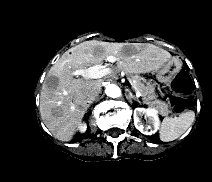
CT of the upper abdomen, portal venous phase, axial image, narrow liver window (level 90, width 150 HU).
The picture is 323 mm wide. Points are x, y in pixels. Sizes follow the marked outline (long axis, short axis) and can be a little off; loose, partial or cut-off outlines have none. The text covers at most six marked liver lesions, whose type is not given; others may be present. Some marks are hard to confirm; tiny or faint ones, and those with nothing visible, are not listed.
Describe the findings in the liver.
At least four marked liver lesions are seen on this slice. (1) Oval hypoattenuating lesion in the left lobe, at (126, 51). This slice passes near its lower end. (2) Hypoattenuating lesion, in the right hepatic lobe, at (52, 82). (3) 20 by 18 mm rounded hypoattenuating focal lesion mostly in the left hepatic lobe, at (98, 51). (4) 19 by 18 mm rounded mildly hypoattenuating focal lesion in the right hepatic lobe, at (56, 112).
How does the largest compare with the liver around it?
Lesion 1's attenuation is about 90 HU; the adjacent liver is about 120 HU.